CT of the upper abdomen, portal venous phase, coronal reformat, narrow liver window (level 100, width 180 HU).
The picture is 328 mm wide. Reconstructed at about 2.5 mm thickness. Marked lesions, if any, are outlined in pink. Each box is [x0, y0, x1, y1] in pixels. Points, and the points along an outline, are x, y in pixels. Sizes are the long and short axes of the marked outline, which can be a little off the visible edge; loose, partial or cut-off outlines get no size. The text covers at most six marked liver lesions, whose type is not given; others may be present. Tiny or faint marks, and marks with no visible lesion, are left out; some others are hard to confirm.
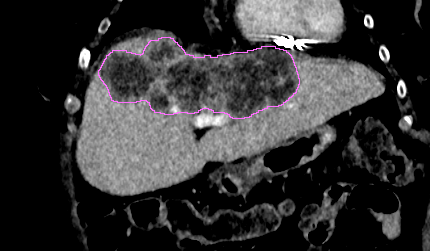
Findings: This plane shows a hypoattenuating lesion in the liver, about 152 x 57 mm overall. It measures about 55 HU against about 110 HU in the liver around it. It enhances only in part, measuring from about 30 to 95 HU. It could be a cluster of lesions or two adjacent lesions that have merged.
Summary: Hypoattenuating lesion in the liver, up to 15.2 cm here.